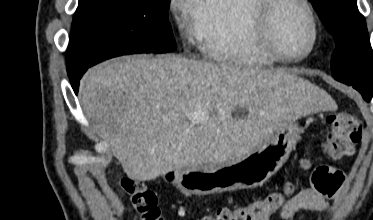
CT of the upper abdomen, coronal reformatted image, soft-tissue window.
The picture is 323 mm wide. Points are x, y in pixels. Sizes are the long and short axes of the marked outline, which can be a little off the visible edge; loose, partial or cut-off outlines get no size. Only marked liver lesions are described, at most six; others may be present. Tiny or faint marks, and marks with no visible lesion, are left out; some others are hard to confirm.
- Findings: Two marked liver lesions are seen on this plane. (1) 45 x 38 mm round hypoattenuating lesion mainly in the right lobe, at (106, 108). (2) 15 x 13 mm round hypoattenuating lesion in the left lobe, at (239, 113).
- Appearance: Lesion 1's attenuation is about 60 HU; the adjacent liver is about 80 HU.
- Impression: Multiple liver lesions in both lobes, up to 4.5 cm here.